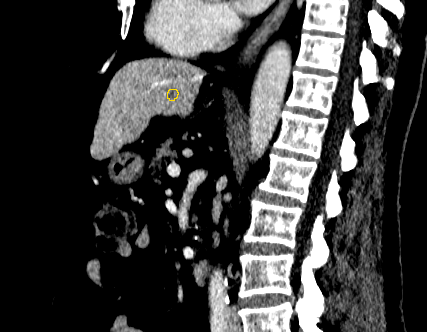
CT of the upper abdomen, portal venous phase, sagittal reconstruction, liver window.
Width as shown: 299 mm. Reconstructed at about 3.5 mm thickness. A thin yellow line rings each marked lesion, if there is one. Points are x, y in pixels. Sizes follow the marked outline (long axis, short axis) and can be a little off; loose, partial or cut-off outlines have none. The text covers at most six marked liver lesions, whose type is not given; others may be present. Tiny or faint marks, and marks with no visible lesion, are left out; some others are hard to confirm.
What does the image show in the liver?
Hypoattenuating lesion in the left hepatic lobe, about 8 x 6 mm. At this size it is too small to characterize.